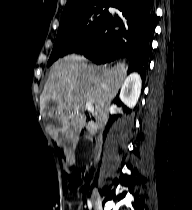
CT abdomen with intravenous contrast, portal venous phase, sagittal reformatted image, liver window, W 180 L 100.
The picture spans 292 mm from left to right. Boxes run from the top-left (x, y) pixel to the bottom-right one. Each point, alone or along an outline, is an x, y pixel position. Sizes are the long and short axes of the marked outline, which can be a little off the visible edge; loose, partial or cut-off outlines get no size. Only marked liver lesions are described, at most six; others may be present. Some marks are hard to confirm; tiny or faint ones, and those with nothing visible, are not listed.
- Findings: A hypoattenuating lesion is seen in the liver; it measures about 85 by 33 mm overall on this plane.
- Appearance: Its attenuation is about 80 HU; the adjacent liver is about 100 HU. It could be a cluster of lesions or two adjacent lesions that have merged.
- Position: Its outline runs through 48,100 53,100 57,104 57,113 62,119 63,123 62,129 64,130 68,126 73,126 76,129 76,134 73,138 73,146 69,151 59,145 57,137 60,130 52,128 49,122 42,122 42,119 40,118 45,102.
- Impression: Hypoattenuating lesion, 8.5 cm, in the liver.